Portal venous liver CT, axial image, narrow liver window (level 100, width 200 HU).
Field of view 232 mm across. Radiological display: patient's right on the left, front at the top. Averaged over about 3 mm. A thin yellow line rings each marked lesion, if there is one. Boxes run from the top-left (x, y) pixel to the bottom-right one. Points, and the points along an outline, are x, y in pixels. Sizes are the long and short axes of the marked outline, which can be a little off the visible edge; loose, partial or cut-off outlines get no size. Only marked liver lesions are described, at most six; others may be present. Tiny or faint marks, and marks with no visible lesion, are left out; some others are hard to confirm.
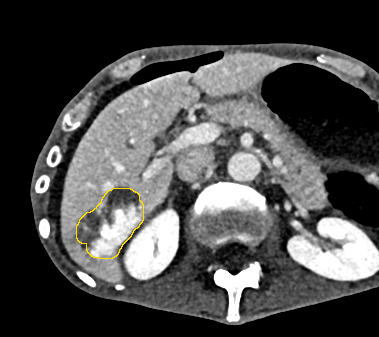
This slice shows an ovoid lesion with heterogeneous contrast enhancement in the right lobe, posteriorly, about 47 x 30 mm. Its values run from about 45 to 205 HU.